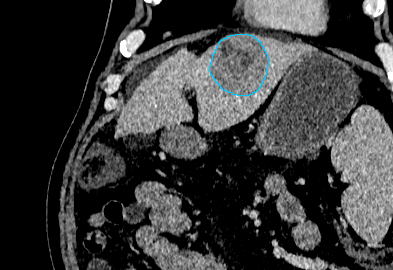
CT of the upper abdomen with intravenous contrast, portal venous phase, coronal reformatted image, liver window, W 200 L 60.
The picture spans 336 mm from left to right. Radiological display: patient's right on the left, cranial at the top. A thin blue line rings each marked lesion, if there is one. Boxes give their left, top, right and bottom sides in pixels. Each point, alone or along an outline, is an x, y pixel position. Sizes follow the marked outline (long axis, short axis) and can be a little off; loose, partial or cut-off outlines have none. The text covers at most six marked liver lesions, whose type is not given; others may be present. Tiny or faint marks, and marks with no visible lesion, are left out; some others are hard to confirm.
On this image: This plane shows a round hypoattenuating lesion in the left hepatic lobe, about 52 by 50 mm. Its attenuation is about 55 HU; the adjacent liver is about 85 HU.
IMPRESSION: Round hypoattenuating lesion, 5.2 cm, in the left hepatic lobe.